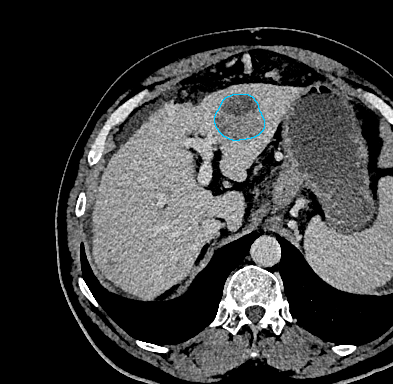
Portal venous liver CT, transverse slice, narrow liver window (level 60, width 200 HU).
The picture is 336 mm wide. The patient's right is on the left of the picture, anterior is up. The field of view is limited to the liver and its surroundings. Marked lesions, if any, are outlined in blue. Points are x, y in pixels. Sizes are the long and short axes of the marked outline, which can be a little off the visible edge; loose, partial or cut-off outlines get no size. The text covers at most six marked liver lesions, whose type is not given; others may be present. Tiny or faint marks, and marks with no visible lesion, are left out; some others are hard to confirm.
- Findings: There is a rounded hypoattenuating, poorly enhancing mass in the left liver lobe, measuring about 42 by 39 mm.
- Appearance: It measures about 50 HU against about 85 HU in the liver around it.
- Impression: Rounded hypoattenuating, poorly enhancing mass in the left liver lobe, up to 4.2 cm here.